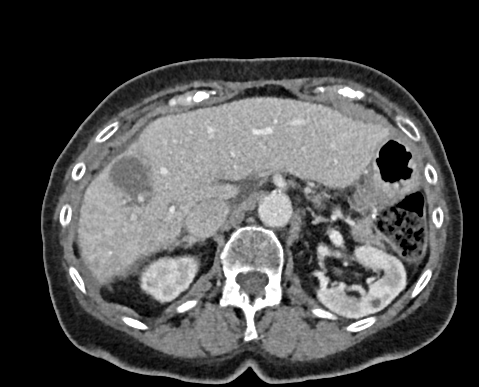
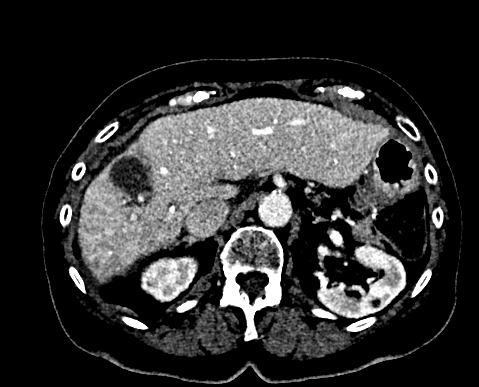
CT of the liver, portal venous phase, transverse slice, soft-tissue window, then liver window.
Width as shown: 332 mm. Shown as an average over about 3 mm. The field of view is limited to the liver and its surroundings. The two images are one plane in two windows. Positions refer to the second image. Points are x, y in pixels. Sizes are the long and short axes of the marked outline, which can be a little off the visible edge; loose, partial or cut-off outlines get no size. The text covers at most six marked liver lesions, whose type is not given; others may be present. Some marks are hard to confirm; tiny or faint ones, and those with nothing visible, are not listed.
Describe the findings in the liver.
There is an ovoid poorly enhancing, hypoattenuating mass lesion in the right liver lobe, measuring about 32 x 25 mm.
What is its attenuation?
It measures about 35 HU against about 105 HU in the liver around it.